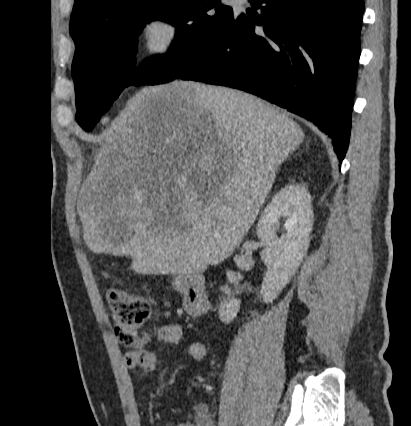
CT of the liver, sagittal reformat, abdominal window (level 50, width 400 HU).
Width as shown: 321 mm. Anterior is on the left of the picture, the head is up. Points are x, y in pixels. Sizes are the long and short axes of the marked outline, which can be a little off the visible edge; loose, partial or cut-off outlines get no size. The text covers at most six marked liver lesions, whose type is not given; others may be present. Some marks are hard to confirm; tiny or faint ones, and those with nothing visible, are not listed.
Large hypoattenuating lesion in the liver. It measures about 40 HU against about 75 HU in the liver around it. It lies at (173, 160).